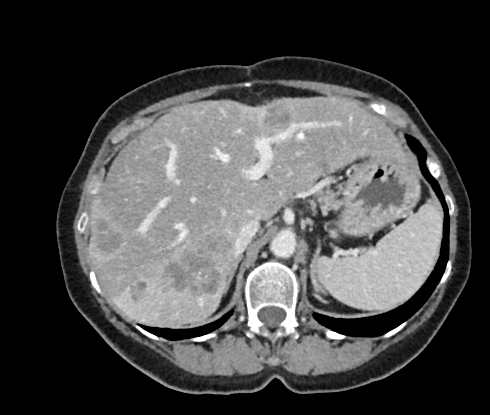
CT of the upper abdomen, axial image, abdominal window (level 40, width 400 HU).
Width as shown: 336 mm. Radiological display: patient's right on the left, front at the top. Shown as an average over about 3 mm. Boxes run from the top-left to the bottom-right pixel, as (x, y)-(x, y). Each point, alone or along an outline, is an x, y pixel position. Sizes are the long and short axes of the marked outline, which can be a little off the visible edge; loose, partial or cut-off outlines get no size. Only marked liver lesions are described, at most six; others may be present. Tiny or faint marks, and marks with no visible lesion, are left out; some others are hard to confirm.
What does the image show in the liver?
This slice shows five marked liver lesions. (1) Hypoattenuating mass mostly in the right hepatic lobe, at (196, 271). (2) 23 by 19 mm hypoattenuating focal lesion in the right hepatic lobe, outline (98, 220) (108, 221) (121, 236) (119, 245) (111, 251) (101, 251) (95, 245) (94, 235). (3) 19 by 17 mm rounded hypoattenuating focal lesion in the left lobe, outline (275, 101) (283, 102) (289, 114) (289, 120) (283, 126) (272, 126) (265, 121) (268, 108). (4) Lesion, 14 by 8 mm, in the right liver lobe, posteriorly, outline (138, 282) (143, 282) (145, 287) (137, 299) (134, 299) (132, 289). (5) Hypoattenuating focal lesion, in the left hepatic lobe, at (323, 166). This slice passes near its lower end.
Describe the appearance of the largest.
Lesion 1 measures about 75 HU against about 105 HU in the liver around it. Its attenuation is heterogeneous, from about 50 to 105 HU.